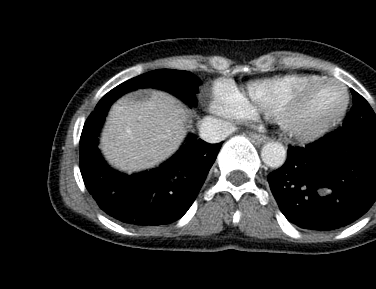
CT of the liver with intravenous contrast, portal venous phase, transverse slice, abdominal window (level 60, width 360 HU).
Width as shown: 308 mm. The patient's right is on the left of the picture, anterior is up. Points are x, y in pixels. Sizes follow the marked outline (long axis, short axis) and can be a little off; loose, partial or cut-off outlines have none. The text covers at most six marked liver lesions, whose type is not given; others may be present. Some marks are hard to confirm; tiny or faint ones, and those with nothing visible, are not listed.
Two focal liver lesions are marked on this slice. (1) Hypoattenuating focal lesion, in the right hepatic lobe, anteriorly, abutting the liver capsule, at (143, 95). (2) Hypoattenuating lesion, in the liver, at (188, 122). This slice passes near its upper end. Lesion 1's attenuation is about 35 HU; the adjacent liver is about 105 HU.